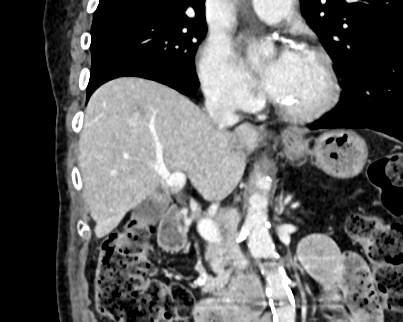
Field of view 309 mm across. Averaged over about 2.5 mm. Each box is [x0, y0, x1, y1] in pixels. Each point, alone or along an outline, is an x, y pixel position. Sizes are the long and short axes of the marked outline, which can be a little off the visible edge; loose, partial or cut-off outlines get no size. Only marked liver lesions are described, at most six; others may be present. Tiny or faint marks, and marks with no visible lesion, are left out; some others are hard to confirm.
Liver CT with intravenous contrast, portal venous phase, coronal reconstruction, soft-tissue window, W 350 L 50.
FINDINGS: Hypoattenuating lesion in the right hepatic lobe. It is hypoattenuating to the liver parenchyma by about 25 HU (100 versus 125 HU). Position: (139, 111).
IMPRESSION: Hypoattenuating lesion in the right hepatic lobe on this plane.